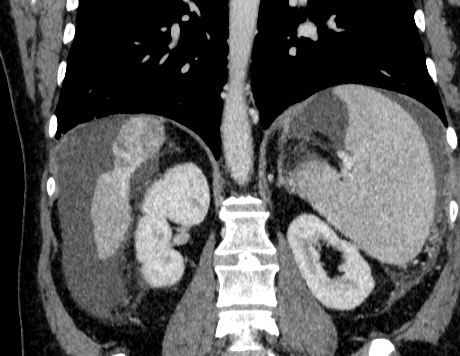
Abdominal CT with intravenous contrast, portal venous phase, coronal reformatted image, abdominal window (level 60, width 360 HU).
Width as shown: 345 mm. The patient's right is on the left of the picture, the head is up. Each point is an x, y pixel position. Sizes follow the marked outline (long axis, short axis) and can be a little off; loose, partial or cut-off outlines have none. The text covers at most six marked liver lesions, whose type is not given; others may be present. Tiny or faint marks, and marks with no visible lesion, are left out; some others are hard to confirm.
FINDINGS: A lesion with heterogeneous contrast enhancement is seen in the right hepatic lobe; it measures about 4.6 x 3.0 cm on this plane. Its values run from about 60 to 135 HU.
Conclusion: Lesion with heterogeneous contrast enhancement, 4.6 cm, in the right hepatic lobe.